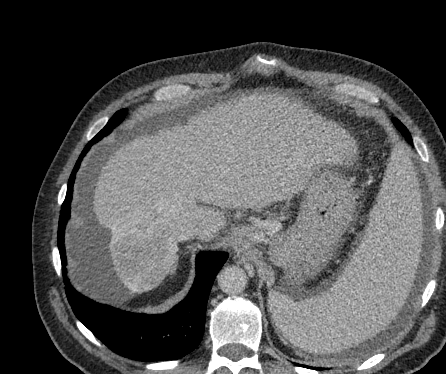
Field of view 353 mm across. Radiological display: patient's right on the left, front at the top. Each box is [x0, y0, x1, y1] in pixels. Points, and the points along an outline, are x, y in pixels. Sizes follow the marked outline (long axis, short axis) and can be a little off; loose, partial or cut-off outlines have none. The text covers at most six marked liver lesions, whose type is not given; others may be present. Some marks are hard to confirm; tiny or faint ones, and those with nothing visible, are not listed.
Liver CT, portal venous phase, transverse slice, soft-tissue window, W 400 L 40.
A hypoattenuating mass is seen mostly in the right hepatic lobe; it measures about 52 by 45 mm on this slice. It is hypoattenuating to the liver parenchyma by about 20 HU (70 versus 90 HU). Position: [112, 227, 169, 286].